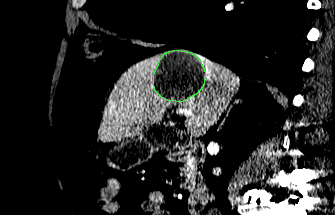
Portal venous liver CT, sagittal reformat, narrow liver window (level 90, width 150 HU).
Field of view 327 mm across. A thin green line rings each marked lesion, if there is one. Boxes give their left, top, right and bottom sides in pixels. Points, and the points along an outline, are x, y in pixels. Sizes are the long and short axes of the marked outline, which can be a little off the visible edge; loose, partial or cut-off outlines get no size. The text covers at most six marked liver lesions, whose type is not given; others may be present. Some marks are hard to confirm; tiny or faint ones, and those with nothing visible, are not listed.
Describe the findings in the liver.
Round hypoattenuating lesion in the liver, about 52 x 48 mm.
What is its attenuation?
It is hypoattenuating to the liver parenchyma by about 65 HU (35 versus 100 HU). Its margin is well defined.